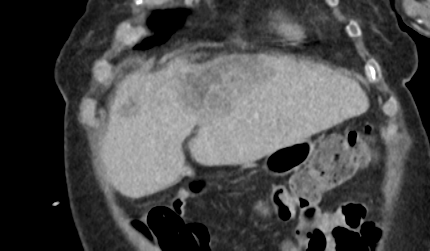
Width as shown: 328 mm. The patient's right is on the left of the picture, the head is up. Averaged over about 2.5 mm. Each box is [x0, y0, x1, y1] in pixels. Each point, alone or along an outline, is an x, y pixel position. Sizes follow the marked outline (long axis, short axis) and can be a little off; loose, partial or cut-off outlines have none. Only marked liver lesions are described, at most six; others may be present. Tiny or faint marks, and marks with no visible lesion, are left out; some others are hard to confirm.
CT of the liver, portal venous phase, coronal reconstruction, soft-tissue window, W 400 L 50.
Findings: At least two marked liver lesions are seen on this plane. (1) Large hypoattenuating mass lesion, mainly in the left lobe, subcapsular, at (208, 91). Only its margin lies in this plane. (2) 1.7 x 1.5 cm round hypoattenuating lesion in the right hepatic lobe, within [118, 98, 139, 117]. Lesion 1's attenuation is about 70 HU; the adjacent liver is about 110 HU. It enhances unevenly, from about 40 to 95 HU.
Summary: Multiple liver lesions in both lobes.